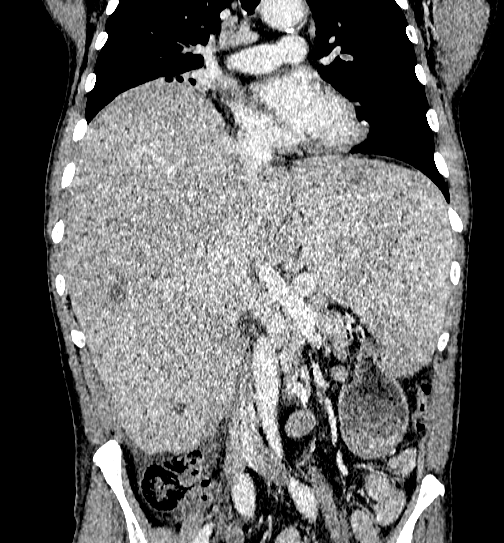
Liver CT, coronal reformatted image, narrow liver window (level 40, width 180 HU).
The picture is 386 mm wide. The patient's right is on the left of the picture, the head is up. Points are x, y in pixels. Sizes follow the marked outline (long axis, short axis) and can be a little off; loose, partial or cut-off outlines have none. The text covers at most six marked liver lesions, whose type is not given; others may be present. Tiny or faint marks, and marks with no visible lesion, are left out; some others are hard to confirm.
On this image: At least two marked liver lesions are seen on this plane. (1) Rounded hypoattenuating lesion, 1.9 x 1.7 cm, in the right liver lobe, at (119, 292). (2) Rounded hypoattenuating focal lesion, 1.2 x 1.1 cm, in the right hepatic lobe, at (178, 408). Lesion 1 measures about 35 HU against about 65 HU in the liver around it.
Summary: Multiple liver lesions in the right lobe, up to 1.9 cm here.